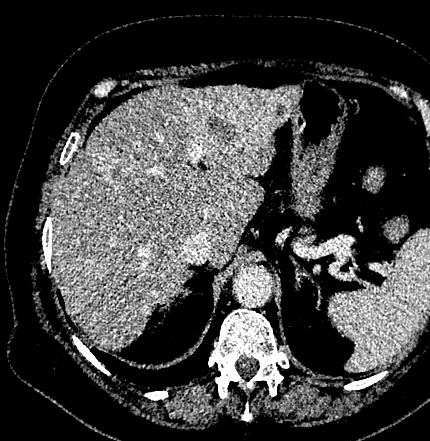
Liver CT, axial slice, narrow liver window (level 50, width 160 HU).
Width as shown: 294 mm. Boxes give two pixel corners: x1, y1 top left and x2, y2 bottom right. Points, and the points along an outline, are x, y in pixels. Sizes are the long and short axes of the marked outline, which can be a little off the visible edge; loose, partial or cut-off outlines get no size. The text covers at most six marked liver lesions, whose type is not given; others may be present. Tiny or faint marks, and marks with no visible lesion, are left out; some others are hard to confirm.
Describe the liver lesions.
This slice shows three marked liver lesions. (1) Hypoattenuating focal lesion, in the left hepatic lobe, at (215, 125). This slice passes near its upper end. (2) 8 mm hypoattenuating lesion in the left lobe, within x1=276 y1=105 x2=284 y2=115. (3) 4 mm hypoattenuating lesion in the right hepatic lobe, within x1=113 y1=169 x2=118 y2=174. At this size, lesion 3 is too small to characterize.
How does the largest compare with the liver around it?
Lesion 1 is hypoattenuating to the liver parenchyma by about 35 HU (40 versus 75 HU).